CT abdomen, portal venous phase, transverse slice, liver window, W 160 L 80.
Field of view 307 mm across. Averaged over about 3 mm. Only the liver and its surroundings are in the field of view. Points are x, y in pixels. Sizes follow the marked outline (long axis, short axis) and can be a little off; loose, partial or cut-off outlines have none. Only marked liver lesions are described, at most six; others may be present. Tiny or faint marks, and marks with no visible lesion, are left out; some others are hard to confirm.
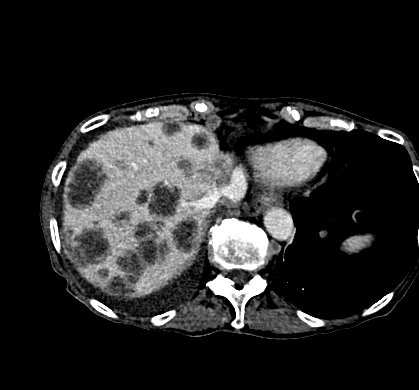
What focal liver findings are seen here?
This slice shows six marked areas, which belong to three liver lesions. (1a) Hypoattenuating part in the right hepatic lobe, 9.7 x 5.3 cm overall, at (88, 250). (1b) 3.8 x 2.7 cm oval hypoattenuating, poorly enhancing part in the right hepatic lobe, at (84, 182). (2a) Hypoattenuating part, in the liver, at (217, 173). (2b) 1.4 x 1.4 cm rounded poorly enhancing, hypoattenuating part in the liver, at (201, 140). (3) Poorly enhancing, hypoattenuating lesion, 1.4 x 1.1 cm, in the liver, at (170, 128). (1c) Poorly enhancing, hypoattenuating part, 1.1 x 0.8 cm, in the right liver lobe, at (123, 217).
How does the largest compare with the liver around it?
Part 1a is hypoattenuating to the liver parenchyma by about 55 HU (45 versus 100 HU). It is partially enhancing, ranging from about 25 to 80 HU. Its outline is notched, as when neighboring lesions touch.